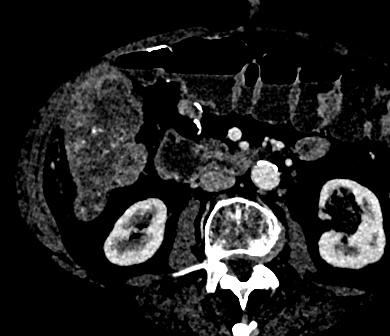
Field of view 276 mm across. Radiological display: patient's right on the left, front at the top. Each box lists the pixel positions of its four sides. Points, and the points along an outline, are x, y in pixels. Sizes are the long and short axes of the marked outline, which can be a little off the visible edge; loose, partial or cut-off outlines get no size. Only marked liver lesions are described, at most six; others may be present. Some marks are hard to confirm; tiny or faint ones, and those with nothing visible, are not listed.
CT abdomen, portal venous phase, axial slice, narrow liver window (level 100, width 160 HU).
On this image: This slice shows a mass mostly in the right hepatic lobe, about 102 by 58 mm. It is partially enhancing, ranging from about 35 to 85 HU. Its outline runs through (117, 77) (129, 83) (141, 106) (142, 122) (133, 137) (133, 142) (143, 150) (143, 163) (131, 181) (111, 188) (97, 213) (88, 217) (80, 213) (77, 208) (79, 192) (71, 168) (65, 127) (78, 108) (79, 98) (85, 89) (106, 78).
Conclusion: Mass, 10.2 cm, mostly in the right hepatic lobe.